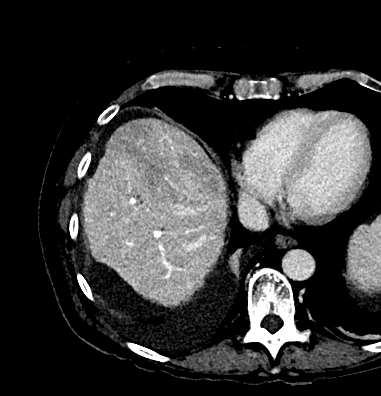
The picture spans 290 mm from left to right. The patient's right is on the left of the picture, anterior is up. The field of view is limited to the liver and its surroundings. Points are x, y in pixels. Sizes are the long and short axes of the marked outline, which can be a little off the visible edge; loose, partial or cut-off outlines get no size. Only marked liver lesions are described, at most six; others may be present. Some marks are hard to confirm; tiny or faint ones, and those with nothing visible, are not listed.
CT of the liver with intravenous contrast, portal venous phase, axial image, narrow liver window (level 100, width 200 HU).
- Findings: This slice shows a large slightly hypoattenuating lesion mainly in the right lobe.
- Appearance: It is hypoattenuating to the liver parenchyma by about 10 HU (115 versus 125 HU). Its outline is notched, as when neighboring lesions touch.
- Position: It lies at (167, 175).
- Impression: Large slightly hypoattenuating lesion mainly in the right lobe.